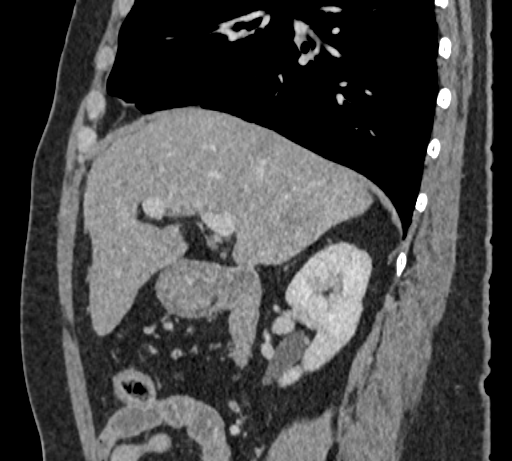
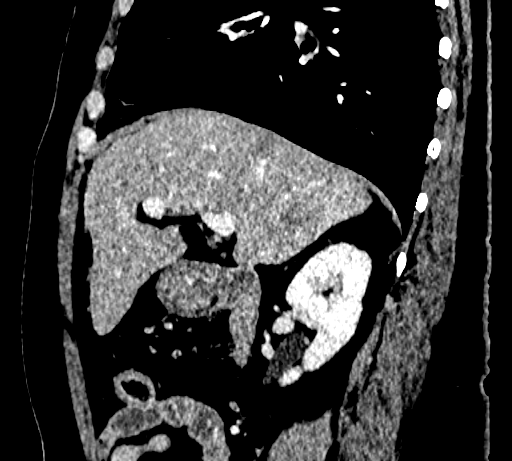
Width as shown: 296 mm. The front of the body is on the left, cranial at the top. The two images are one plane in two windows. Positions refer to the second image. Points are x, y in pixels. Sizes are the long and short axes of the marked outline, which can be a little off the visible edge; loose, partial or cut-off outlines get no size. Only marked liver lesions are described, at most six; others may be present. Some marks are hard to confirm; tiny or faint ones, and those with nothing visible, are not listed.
Portal venous CT of the liver, sagittal reformat, soft-tissue window, then liver window.
FINDINGS: An ovoid hypoattenuating lesion is seen in the liver; it measures about 13 by 10 mm on this plane. It measures about 55 HU against about 80 HU in the liver around it. It lies at (262, 147).
Conclusion: Ovoid hypoattenuating lesion in the liver, 1.3 cm on this plane.